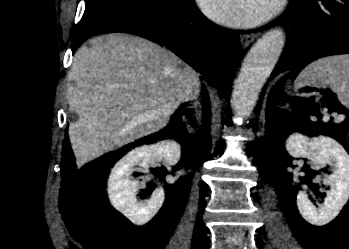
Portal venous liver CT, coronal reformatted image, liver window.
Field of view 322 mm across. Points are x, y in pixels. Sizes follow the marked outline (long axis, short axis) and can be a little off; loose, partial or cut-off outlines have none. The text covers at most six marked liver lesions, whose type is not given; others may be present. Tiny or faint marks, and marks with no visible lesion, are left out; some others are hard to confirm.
FINDINGS: Three focal liver lesions are marked on this plane. (1) 11 by 10 mm hypoattenuating, poorly enhancing focal lesion in the right hepatic lobe, at (72, 116). (2) 6 by 4 mm hypoattenuating lesion in the right liver lobe, subcapsular, at (87, 44). (3) Hypoattenuating focal lesion in the right hepatic lobe, at (180, 65). Only its margin lies in this plane. Lesion 2 is too small to characterize. Lesion 1 measures about 50 HU against about 115 HU in the liver around it. It is well defined.
Impression: Three liver lesions in the right lobe, the largest 1.1 cm on this plane. All are hypoattenuating to the liver.